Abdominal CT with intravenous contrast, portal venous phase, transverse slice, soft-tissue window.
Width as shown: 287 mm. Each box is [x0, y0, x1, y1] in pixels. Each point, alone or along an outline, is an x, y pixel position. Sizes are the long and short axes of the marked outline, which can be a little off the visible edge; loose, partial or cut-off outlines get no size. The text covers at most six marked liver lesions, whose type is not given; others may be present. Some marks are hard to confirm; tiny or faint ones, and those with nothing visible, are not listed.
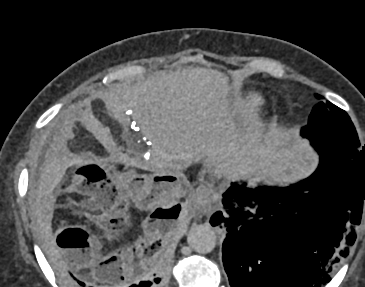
Findings: There is a hypoattenuating focal lesion in the liver. It is larger on the slices below. Its attenuation is about 45 HU; the adjacent liver is about 75 HU. Location on the image: (290, 142).
Conclusion: Hypoattenuating focal lesion in the liver on this slice.